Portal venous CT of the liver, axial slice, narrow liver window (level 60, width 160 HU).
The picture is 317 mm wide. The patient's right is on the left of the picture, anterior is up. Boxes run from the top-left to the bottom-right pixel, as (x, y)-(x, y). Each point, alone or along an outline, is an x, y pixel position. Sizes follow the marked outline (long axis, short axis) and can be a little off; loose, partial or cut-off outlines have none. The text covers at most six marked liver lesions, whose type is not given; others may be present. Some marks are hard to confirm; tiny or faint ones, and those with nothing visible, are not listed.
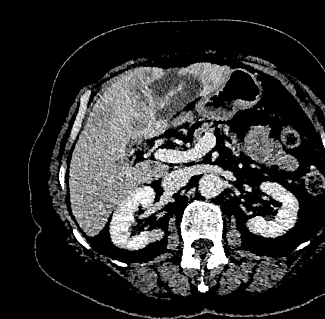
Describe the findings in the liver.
Four marked liver lesions are seen on this slice. (1) Large hypoattenuating, poorly enhancing mass, mainly in the left lobe, subcapsular, at (168, 95). (2) Slightly hypoattenuating lesion in the right hepatic lobe, toward the front, at (104, 114). It is larger on the slices above. (3) Poorly enhancing, hypoattenuating lesion in the right lobe, at (130, 145). This slice passes near its upper end. (4) Hypoattenuating lesion in the liver, at (137, 123).
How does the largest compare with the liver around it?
Lesion 1 measures about 40 HU against about 75 HU in the liver around it.